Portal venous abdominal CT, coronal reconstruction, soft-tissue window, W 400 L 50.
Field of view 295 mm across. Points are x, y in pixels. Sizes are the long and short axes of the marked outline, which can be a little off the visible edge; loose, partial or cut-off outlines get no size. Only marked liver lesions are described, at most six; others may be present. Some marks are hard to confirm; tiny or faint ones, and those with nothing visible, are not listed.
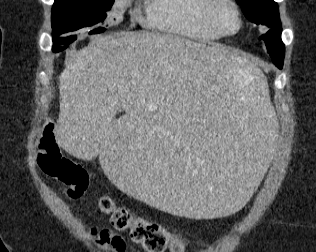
- Findings: A hyperattenuating lesion is seen in the liver.
- Appearance: Its attenuation is about 130 HU; the adjacent liver is about 100 HU.
- Position: (241, 75).
- Impression: Hyperattenuating lesion in the liver.